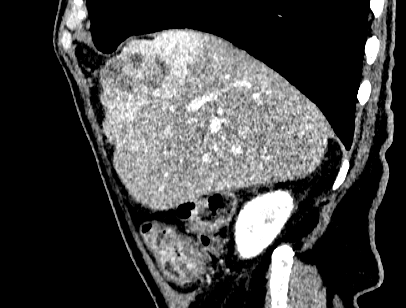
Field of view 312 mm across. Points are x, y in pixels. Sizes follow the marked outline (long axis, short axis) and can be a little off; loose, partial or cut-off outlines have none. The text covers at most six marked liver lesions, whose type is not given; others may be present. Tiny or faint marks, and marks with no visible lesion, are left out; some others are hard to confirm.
CT abdomen with intravenous contrast, portal venous phase, sagittal reformatted image, liver window, W 180 L 50.
An oval hypoattenuating mass lesion is seen in the liver; it measures about 5.1 x 3.3 cm on this plane. It is hypoattenuating to the liver parenchyma by about 30 HU (65 versus 95 HU). It is partially enhancing, ranging from about 30 to 100 HU.